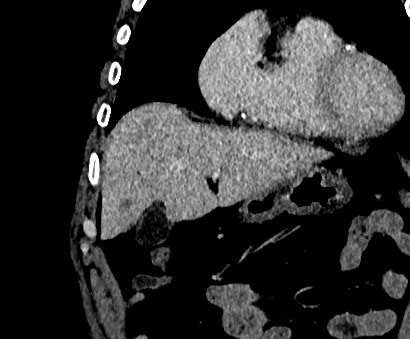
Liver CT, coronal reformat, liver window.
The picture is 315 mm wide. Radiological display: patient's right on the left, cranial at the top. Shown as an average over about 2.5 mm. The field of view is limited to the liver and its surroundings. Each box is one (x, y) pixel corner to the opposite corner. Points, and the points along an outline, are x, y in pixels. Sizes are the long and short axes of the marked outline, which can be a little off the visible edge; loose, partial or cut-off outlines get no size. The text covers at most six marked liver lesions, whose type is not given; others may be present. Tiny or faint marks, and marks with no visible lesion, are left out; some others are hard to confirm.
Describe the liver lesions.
This plane shows a hypoattenuating lesion in the right hepatic lobe, about 1.0 x 0.8 cm.
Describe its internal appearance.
It is hypoattenuating to the liver parenchyma by about 30 HU (55 versus 85 HU).
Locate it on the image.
Outline: 123,200 131,201 131,206 127,210 122,210 120,207.